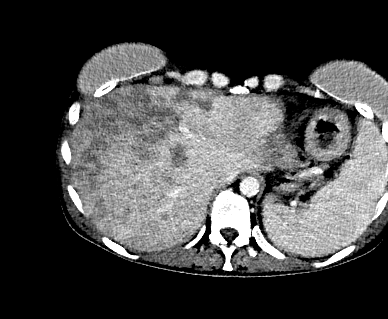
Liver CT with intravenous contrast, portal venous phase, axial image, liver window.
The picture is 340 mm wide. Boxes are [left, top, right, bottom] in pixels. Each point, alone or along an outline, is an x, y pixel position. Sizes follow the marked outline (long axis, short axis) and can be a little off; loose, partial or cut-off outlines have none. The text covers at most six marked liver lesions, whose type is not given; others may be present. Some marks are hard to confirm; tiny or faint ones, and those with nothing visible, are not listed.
At least two marked liver lesions are seen on this slice. (1) Large hypoattenuating lesion mostly in the right hepatic lobe, at (150, 119). (2) Hypoattenuating lesion, 21 x 15 mm, in the liver, outline 176,143 179,143 185,147 186,160 183,164 179,166 173,166 171,164 171,155 169,150 169,148. Lesion 1 is hypoattenuating to the liver parenchyma by about 20 HU (65 versus 85 HU). It may consist of adjoining lesions.